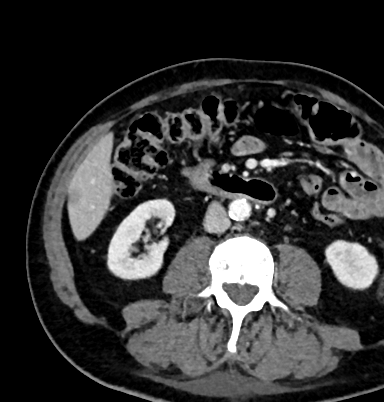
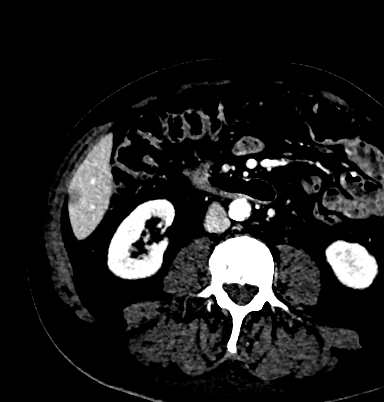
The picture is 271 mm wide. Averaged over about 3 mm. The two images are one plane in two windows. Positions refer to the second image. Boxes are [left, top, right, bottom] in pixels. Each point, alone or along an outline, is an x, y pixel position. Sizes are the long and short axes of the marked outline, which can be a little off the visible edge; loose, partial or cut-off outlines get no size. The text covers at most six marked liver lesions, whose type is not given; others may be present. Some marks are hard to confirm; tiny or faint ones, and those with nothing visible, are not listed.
CT of the liver, axial image, soft-tissue window, then liver window.
- Findings: Hypoattenuating focal lesion in the right lobe, about 0.9 cm.
- Position: Its bounding box is [69, 190, 80, 202].
- Impression: Hypoattenuating focal lesion in the right lobe, 9 mm on this slice.